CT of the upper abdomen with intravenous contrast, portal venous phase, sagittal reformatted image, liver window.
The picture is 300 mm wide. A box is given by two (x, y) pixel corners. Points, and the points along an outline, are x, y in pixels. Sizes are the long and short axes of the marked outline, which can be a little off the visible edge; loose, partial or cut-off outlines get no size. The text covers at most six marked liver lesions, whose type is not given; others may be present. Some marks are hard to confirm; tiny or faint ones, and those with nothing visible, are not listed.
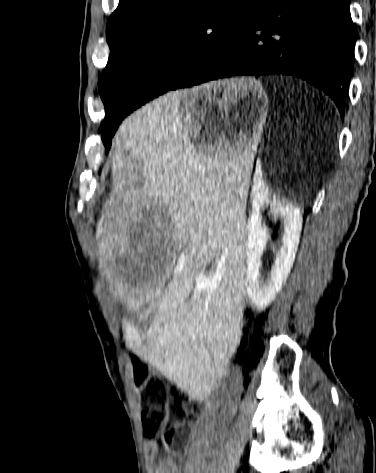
- Findings: This plane shows two marked liver lesions. (1) Rounded hypoattenuating lesion, 70 x 68 mm, mainly in the right lobe, outline (223, 83) (254, 85) (254, 89) (260, 95) (263, 107) (252, 144) (245, 149) (238, 149) (231, 157) (220, 159) (219, 157) (207, 157) (206, 154) (199, 154) (193, 147) (184, 127) (179, 105) (186, 90) (210, 88) (211, 85) (222, 85). (2) 79 x 47 mm hypoattenuating lesion mostly in the right hepatic lobe, outline (138, 203) (163, 205) (174, 220) (177, 249) (173, 267) (158, 287) (146, 297) (129, 297) (123, 283) (114, 277) (113, 258) (117, 250) (123, 250) (126, 247) (127, 223) (130, 213).
- Appearance: Lesion 1's attenuation is about 50 HU; the adjacent liver is about 100 HU. It enhances only in part, measuring from about 20 to 85 HU.
- Impression: Two liver lesions in the right lobe, the largest 7.9 cm on this plane.